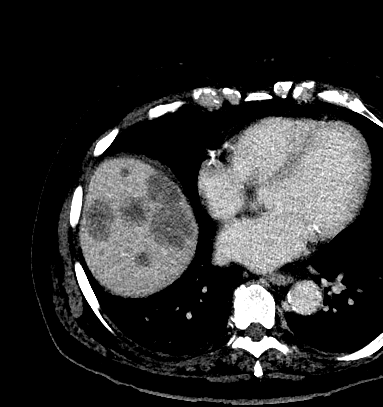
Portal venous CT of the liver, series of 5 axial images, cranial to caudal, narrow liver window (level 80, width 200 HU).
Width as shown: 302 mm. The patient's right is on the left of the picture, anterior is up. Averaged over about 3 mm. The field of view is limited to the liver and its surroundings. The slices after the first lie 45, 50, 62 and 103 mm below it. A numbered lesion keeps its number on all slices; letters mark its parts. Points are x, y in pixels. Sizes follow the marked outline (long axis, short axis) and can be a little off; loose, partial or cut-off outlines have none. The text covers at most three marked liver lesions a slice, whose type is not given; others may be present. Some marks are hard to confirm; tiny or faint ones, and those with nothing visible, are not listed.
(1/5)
Three focal liver lesions are marked on this slice. (1) Hypoattenuating, poorly enhancing lesion, 8.8 x 5.3 cm overall, mostly in the right hepatic lobe, at (161, 209). (2) Hypoattenuating, poorly enhancing focal lesion, in the right hepatic lobe, posteriorly, at (142, 259). This slice passes near its lower end. (3) 0.7 cm hypoattenuating lesion in the right lobe, at (125, 172). Lesion 3 is too small to characterize. Lesion 1's attenuation is about 55 HU; the adjacent liver is about 100 HU. Its outline is notched, as when neighboring lesions touch.
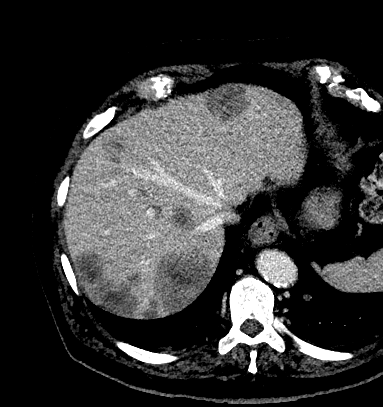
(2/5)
There are six marked areas on this slice; they are parts of five liver lesions. (4a) Hypoattenuating, poorly enhancing part, 7.1 x 4.2 cm, mainly in the right lobe, at (178, 278). (4b) Hypoattenuating, poorly enhancing part in the right liver lobe, abutting the liver capsule, 6.4 x 3.8 cm overall, at (119, 297). (5) Poorly enhancing, hypoattenuating lesion, 3.4 x 2.8 cm, in the left liver lobe, subcapsular, at (229, 101). Part 4a measures about 60 HU against about 95 HU in the liver around it.
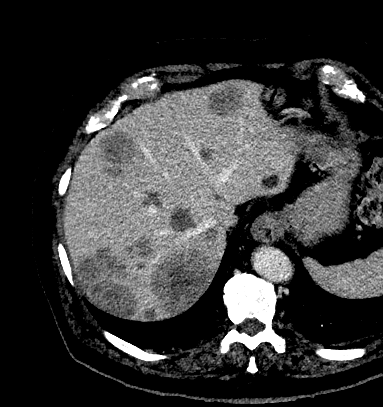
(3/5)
There are ten marked areas on this slice; they are parts of seven liver lesions. (4a) 5.9 x 4.2 cm oval poorly enhancing, hypoattenuating part mainly in the right lobe, subcapsular, at (177, 280). (4b) Hypoattenuating, poorly enhancing part, 6.0 x 4.0 cm, in the right lobe, posteriorly, subcapsular, at (111, 282). (6) Hypoattenuating lesion, 3.8 x 3.1 cm, in the right lobe, anteriorly, at (117, 149). Part 4a is hypoattenuating to the liver parenchyma by about 40 HU (55 versus 95 HU).
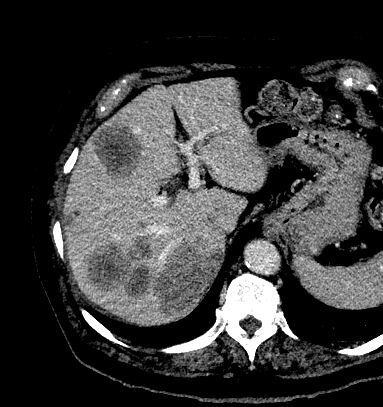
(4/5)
Four focal liver lesions are marked on this slice. (4) Lobulated hypoattenuating mass lesion mainly in the right lobe, 11.0 x 4.9 cm overall, at (190, 268). (6) Hypoattenuating, poorly enhancing mass lesion, 4.4 x 3.5 cm, in the right hepatic lobe, toward the front, at (119, 150). (7) 0.8 cm hypoattenuating lesion in the right hepatic lobe, at (68, 220). At this size, lesion 7 is too small to characterize. Lesion 4 measures about 60 HU against about 95 HU in the liver around it. It may consist of adjoining lesions.
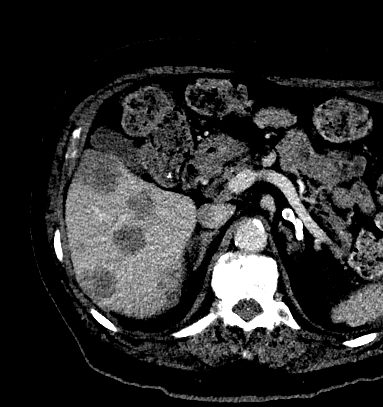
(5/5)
This slice shows five marked areas, which belong to three liver lesions. (8) 3.8 x 3.4 cm rounded poorly enhancing, hypoattenuating lesion in the right liver lobe, at (98, 171). (9) 3.1 x 2.6 cm round hypoattenuating, poorly enhancing lesion in the right hepatic lobe, toward the back, at (99, 284). (4a) Hypoattenuating, poorly enhancing part, in the right hepatic lobe, at (129, 240). It is larger on the slices above. Lesion 8's attenuation is about 55 HU; the adjacent liver is about 95 HU.
Impression: More than 15 liver lesions are marked in the scan in both lobes. The largest spans 118 mm transverse, 108 mm anteroposterior and 117 mm craniocaudal, volume about 260 mL.